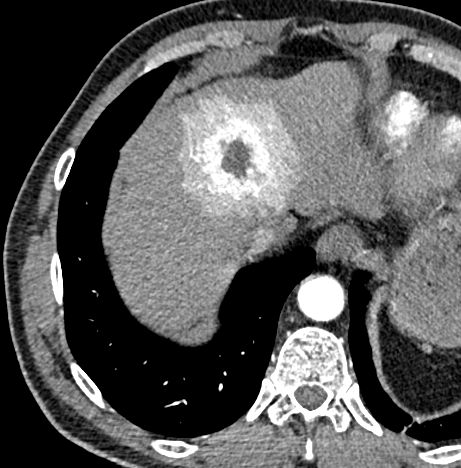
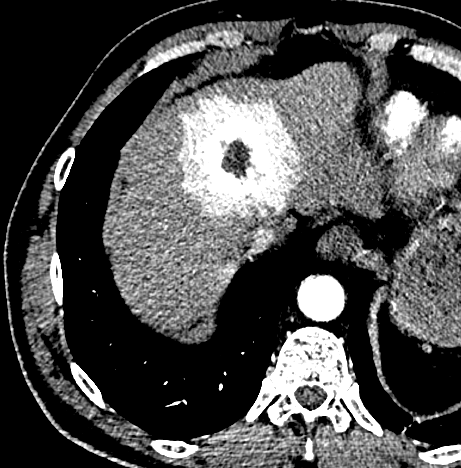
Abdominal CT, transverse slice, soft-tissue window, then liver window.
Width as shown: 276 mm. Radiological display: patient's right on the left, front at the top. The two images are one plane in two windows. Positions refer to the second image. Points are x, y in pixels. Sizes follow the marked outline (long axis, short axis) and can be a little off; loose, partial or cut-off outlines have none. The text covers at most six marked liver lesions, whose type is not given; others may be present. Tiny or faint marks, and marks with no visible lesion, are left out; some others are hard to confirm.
There is a round heterogeneous mass lesion in the liver, measuring about 7.7 x 7.0 cm.